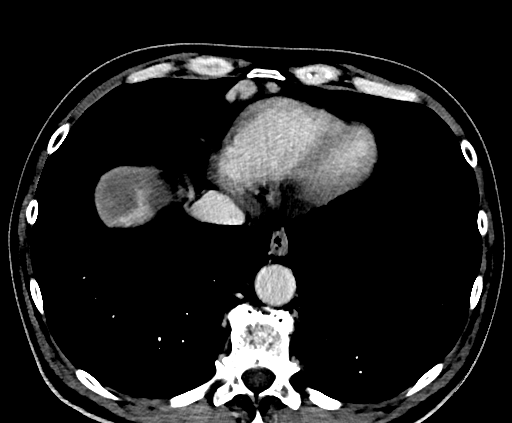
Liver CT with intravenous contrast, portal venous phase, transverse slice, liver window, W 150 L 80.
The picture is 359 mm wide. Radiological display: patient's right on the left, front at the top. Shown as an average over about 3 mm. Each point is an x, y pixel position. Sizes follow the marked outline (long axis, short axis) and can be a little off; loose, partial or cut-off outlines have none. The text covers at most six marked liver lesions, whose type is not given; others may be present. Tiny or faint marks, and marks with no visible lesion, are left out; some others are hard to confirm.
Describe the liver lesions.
Large hypoattenuating lesion mostly in the right hepatic lobe. This slice passes near its upper end.
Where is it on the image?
It lies at (120, 192).